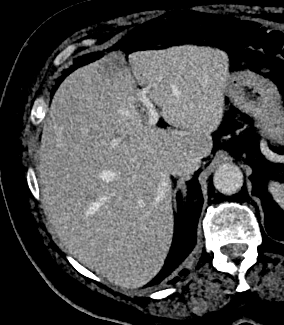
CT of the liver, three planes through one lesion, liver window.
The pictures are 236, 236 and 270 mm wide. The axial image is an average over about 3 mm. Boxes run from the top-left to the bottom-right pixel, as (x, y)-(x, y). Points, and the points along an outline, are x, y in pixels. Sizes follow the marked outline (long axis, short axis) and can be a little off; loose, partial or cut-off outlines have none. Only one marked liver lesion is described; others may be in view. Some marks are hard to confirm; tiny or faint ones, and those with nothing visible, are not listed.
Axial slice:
This slice shows a hypoattenuating lesion mainly in the right lobe, subcapsular, about 21 by 18 mm. Its attenuation is about 55 HU; the adjacent liver is about 75 HU. Position: (102, 54)-(126, 74).
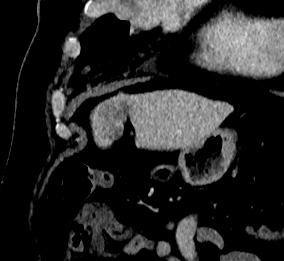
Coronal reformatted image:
Location on the image: (114, 115).
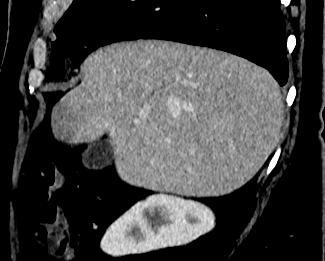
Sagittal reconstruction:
31 by 19 mm. Position: (54, 104)-(75, 140).
Impression: Hypoattenuating lesion mainly in the right lobe.